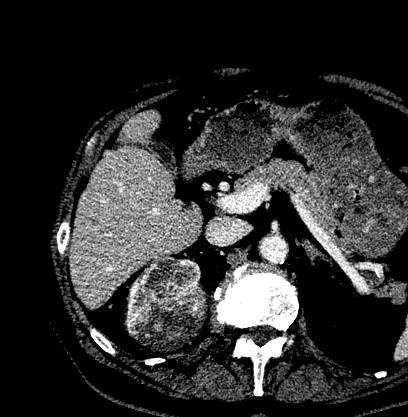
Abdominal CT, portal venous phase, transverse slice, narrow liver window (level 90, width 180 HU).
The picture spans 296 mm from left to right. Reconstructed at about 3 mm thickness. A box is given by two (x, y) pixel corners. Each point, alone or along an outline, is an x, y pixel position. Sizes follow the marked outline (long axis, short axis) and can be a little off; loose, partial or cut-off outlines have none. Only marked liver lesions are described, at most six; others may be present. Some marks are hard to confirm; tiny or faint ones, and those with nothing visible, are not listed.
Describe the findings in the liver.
A hypoattenuating lesion is seen in the right liver lobe; it measures about 0.3 cm on this slice. At this size it is too small to characterize.
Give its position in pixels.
It lies within (92, 219)-(96, 223).